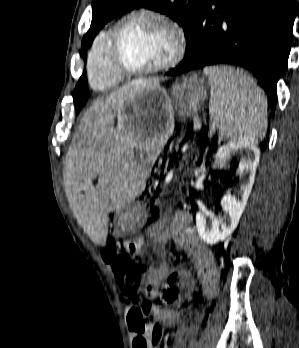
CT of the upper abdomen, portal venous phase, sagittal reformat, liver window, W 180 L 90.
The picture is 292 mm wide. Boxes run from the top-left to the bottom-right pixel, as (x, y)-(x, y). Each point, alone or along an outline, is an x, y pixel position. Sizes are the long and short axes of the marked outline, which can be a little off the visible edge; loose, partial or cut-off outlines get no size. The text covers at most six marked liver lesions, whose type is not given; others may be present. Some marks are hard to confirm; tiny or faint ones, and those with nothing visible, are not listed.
Findings: This plane shows two marked areas that join into one lesion outside it. (1a) Hypoattenuating part, 56 by 48 mm, in the left liver lobe, within (123, 90)-(169, 144). (1b) Hypoattenuating part, 25 by 20 mm, in the left liver lobe, within (132, 147)-(153, 169). Part 1a is hypoattenuating to the liver parenchyma by about 35 HU (65 versus 100 HU).